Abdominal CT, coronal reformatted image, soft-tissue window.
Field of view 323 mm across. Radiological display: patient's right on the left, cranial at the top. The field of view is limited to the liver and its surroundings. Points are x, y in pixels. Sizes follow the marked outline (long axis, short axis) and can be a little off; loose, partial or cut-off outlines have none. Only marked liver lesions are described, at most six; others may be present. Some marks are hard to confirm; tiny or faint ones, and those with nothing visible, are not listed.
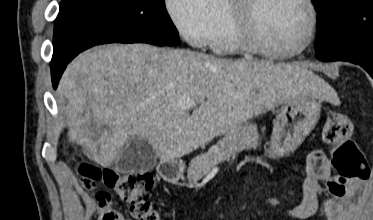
At least two marked liver lesions are seen on this plane. (1) Large hypoattenuating lesion in the right liver lobe, at (94, 126). (2) Hypoattenuating lesion, 4 mm, in the left liver lobe, at (256, 90). Lesion 2 is too small to characterize. Lesion 1's attenuation is about 60 HU; the adjacent liver is about 80 HU. It could be a cluster of lesions or two adjacent lesions that have merged.